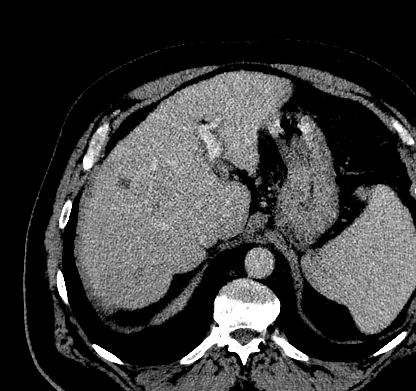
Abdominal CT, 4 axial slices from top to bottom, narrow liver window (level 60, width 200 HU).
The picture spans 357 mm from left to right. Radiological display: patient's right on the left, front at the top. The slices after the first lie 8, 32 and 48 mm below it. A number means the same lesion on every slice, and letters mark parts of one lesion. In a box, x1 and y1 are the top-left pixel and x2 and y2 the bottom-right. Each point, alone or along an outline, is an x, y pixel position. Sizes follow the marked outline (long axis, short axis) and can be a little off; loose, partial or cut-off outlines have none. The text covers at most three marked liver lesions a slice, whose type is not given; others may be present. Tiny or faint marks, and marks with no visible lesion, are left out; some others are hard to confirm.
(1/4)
(1) Rounded hypoattenuating lesion in the right liver lobe, about 12 by 11 mm. Its attenuation is about 30 HU; the adjacent liver is about 75 HU. Its bounding box is x1=118 y1=176 x2=130 y2=188.
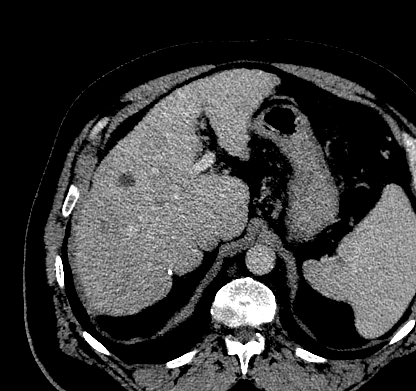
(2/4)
(1) Hypoattenuating lesion in the right lobe, about 15 by 12 mm. Its attenuation is about 20 HU; the adjacent liver is about 75 HU. Position: x1=118 y1=173 x2=134 y2=187.
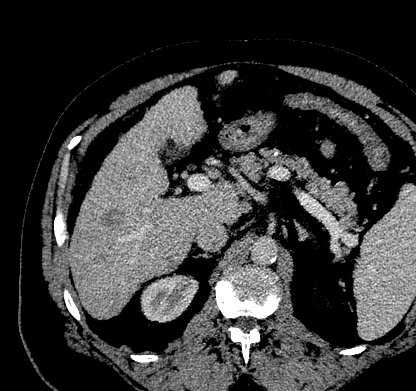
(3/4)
(2) There is a round hypoattenuating lesion in the right lobe. This slice passes near its upper end. Its attenuation is about 50 HU; the adjacent liver is about 75 HU. Location on the image: (110, 219).
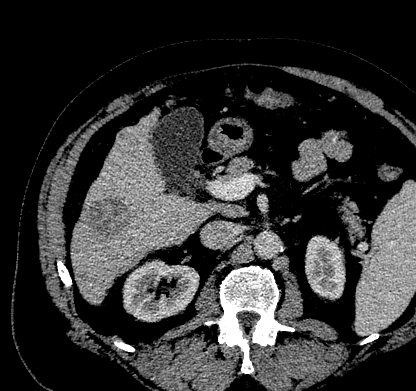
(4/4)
(2) There is a hypoattenuating lesion in the right hepatic lobe, measuring about 38 by 31 mm. It measures about 50 HU against about 70 HU in the liver around it. Location on the image: x1=85 y1=199 x2=128 y2=235.
Conclusion: These slices show two marked liver lesions in the right lobe. The largest spans 39 mm transverse, 33 mm anteroposterior and 38 mm craniocaudal, volume about 24 mL.